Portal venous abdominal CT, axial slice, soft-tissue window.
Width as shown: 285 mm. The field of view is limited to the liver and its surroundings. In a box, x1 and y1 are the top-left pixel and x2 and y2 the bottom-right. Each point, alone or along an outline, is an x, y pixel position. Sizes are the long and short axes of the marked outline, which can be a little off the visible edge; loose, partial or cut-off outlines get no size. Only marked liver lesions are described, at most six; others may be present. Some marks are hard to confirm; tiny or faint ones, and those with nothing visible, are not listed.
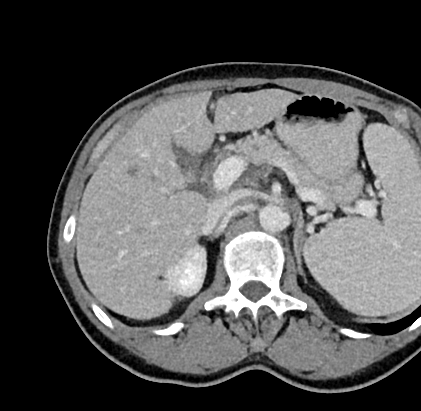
FINDINGS: There is a hypoattenuating lesion in the right liver lobe, measuring about 8 mm. Outline: 131,165 135,165 138,169 134,175 130,175 127,172 128,167.
Impression: Hypoattenuating lesion in the right liver lobe, up to 8 mm here.